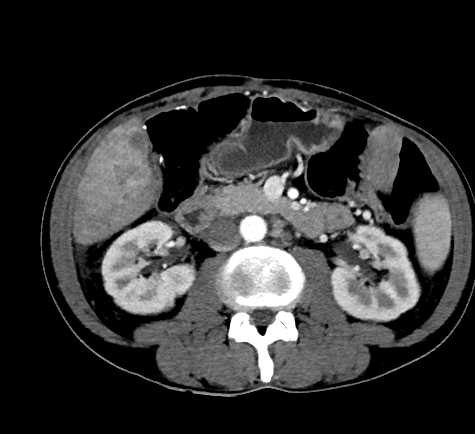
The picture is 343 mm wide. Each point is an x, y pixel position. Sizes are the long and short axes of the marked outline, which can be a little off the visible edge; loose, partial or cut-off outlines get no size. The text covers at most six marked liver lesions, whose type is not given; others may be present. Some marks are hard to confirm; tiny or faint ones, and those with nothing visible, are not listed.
CT of the upper abdomen, transverse slice, liver window.
On this image: A rounded hypoattenuating lesion is seen in the right hepatic lobe; it measures about 13 x 12 mm on this slice. It is hypoattenuating to the liver parenchyma by about 30 HU (50 versus 80 HU). It lies at (137, 140).
Conclusion: Rounded hypoattenuating lesion in the right hepatic lobe, 1.3 cm on this slice.